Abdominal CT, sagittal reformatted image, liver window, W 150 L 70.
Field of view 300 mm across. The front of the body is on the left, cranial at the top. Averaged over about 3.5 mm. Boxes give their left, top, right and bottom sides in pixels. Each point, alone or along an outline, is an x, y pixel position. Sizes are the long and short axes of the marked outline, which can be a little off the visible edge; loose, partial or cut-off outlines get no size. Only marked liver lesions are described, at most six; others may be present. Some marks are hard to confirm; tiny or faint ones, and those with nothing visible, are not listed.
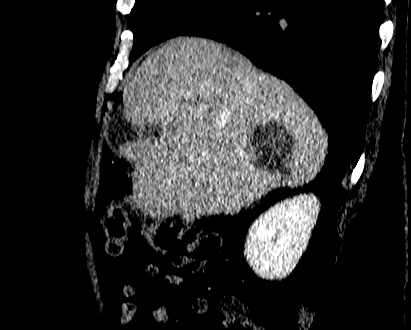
{"findings": "There is a hypoattenuating lesion in the right liver lobe, toward the back, measuring about 45 x 34 mm.", "appearance": "It measures about 30 HU against about 85 HU in the liver around it.", "position": "Its outline runs through (269, 122) (279, 123) (288, 131) (293, 138) (290, 161) (288, 164) (290, 173) (287, 178) (283, 178) (278, 173) (274, 173) (273, 171) (260, 169) (254, 163) (254, 156) (249, 147) (250, 136) (256, 126) (265, 125).", "impression": "Hypoattenuating lesion in the right liver lobe, 4.5 cm on this plane."}